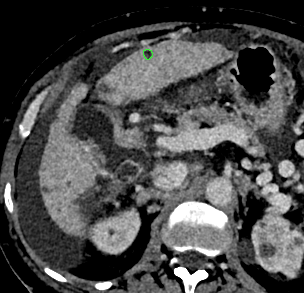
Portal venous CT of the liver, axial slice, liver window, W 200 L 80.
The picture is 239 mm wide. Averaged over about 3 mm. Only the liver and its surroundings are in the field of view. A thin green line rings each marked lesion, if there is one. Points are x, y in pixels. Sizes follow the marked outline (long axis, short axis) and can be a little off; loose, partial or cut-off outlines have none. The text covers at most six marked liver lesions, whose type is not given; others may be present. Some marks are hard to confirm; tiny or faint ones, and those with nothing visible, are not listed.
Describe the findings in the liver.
A hypoattenuating focal lesion is seen in the left liver lobe; it measures about 7 mm on this slice. At this size it is too small to characterize.